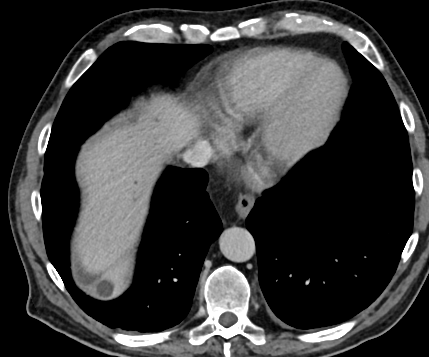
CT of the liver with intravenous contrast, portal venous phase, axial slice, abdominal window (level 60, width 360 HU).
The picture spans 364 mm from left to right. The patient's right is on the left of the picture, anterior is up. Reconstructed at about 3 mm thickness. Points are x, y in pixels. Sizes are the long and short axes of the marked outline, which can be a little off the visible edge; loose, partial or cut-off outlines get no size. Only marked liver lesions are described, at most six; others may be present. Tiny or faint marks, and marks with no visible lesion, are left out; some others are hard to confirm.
Description: Three focal liver lesions are marked on this slice. (1) 16 by 15 mm round hypoattenuating lesion in the right hepatic lobe, toward the back, abutting the liver capsule, at (104, 288). (2) 4 mm hypoattenuating lesion in the right liver lobe, at (135, 182). (3) 4 mm hypoattenuating focal lesion in the right lobe, at (134, 199). Lesions 2 and 3 are too small to characterize. Lesion 1 measures about 10 HU against about 100 HU in the liver around it.
Impression: Multiple liver lesions in the right lobe, up to 1.6 cm here. All are hypoattenuating to the liver.